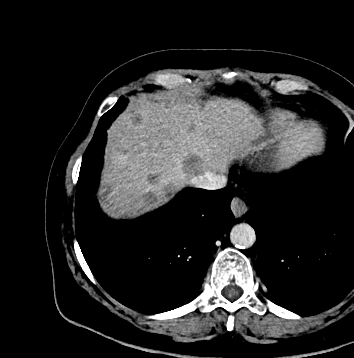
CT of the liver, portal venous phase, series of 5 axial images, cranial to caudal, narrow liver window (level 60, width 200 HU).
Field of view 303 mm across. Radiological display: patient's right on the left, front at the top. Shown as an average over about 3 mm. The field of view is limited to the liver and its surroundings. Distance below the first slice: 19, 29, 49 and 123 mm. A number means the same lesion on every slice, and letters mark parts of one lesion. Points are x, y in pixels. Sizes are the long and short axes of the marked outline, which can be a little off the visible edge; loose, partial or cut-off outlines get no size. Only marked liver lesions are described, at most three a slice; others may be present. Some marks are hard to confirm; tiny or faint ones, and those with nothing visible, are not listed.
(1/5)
Six focal liver lesions are marked on this slice. (1) Round hypoattenuating, poorly enhancing lesion, 2.0 x 1.9 cm, in the liver, at (192, 165). (2) 1.2 x 1.0 cm hypoattenuating focal lesion in the right hepatic lobe, at (149, 197). (3) 1.0 x 1.0 cm hypoattenuating, poorly enhancing focal lesion in the liver, subcapsular, at (169, 189). Lesion 1 is hypoattenuating to the liver parenchyma by about 30 HU (60 versus 90 HU).
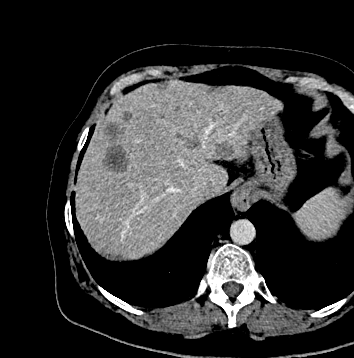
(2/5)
This slice shows at least five marked areas, which belong to at least four liver lesions. (4) 2.4 x 2.2 cm round hypoattenuating, poorly enhancing lesion in the right liver lobe, at (115, 159). (5a) 1.6 x 1.4 cm round poorly enhancing, hypoattenuating part in the right hepatic lobe, toward the front, at (113, 131). (6) 1.6 x 1.3 cm hypoattenuating, poorly enhancing lesion in the left liver lobe, at (224, 150). Lesion 4 measures about 40 HU against about 75 HU in the liver around it.
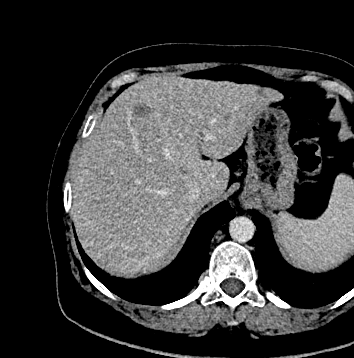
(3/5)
Two marked liver lesions are seen on this slice. (7) 1.5 x 1.1 cm oval poorly enhancing, hypoattenuating focal lesion in the liver, at (140, 110). (8) Hypoattenuating lesion in the liver, at (183, 171). This slice passes near its upper end. Lesion 7's attenuation is about 45 HU; the adjacent liver is about 80 HU.
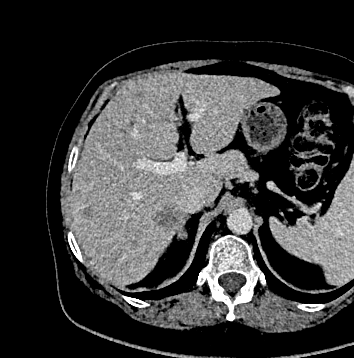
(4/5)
At least two marked liver lesions are seen on this slice. (9) 2.4 x 2.2 cm rounded hypoattenuating lesion in the right liver lobe, at (168, 216). (10) 0.9 cm hypoattenuating lesion in the right hepatic lobe, at (87, 212). Lesion 10 is too small to characterize. Lesion 9's attenuation is about 50 HU; the adjacent liver is about 80 HU.
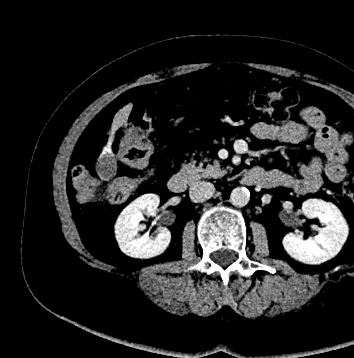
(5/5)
(11) This slice shows a lesion in the right liver lobe, about 2.4 x 1.6 cm.
Summary: More than 15 liver lesions are marked in the scan in both lobes. The largest by volume is 2.2 x 2.4 x 2.2 cm in extent (transverse x anteroposterior x craniocaudal), about 5.8 mL.